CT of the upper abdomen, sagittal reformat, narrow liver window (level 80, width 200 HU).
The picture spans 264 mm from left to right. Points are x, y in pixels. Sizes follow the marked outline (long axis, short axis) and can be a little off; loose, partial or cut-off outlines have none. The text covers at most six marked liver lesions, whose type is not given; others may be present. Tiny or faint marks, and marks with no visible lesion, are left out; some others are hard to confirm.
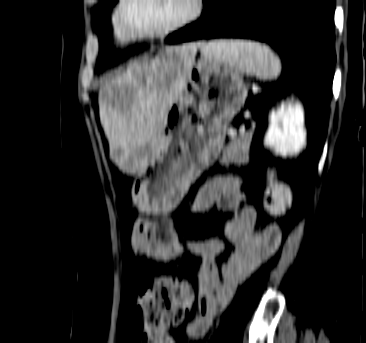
FINDINGS: This plane shows three marked areas, which belong to two liver lesions. (1) Large faintly hypoattenuating lesion, in the left liver lobe, at (160, 68). (2a) Hypoattenuating part in the left lobe, at (145, 151). (2b) Hypoattenuating part in the left hepatic lobe, at (118, 152). Lesion 1 measures about 85 HU against about 100 HU in the liver around it. It could be a cluster of lesions or two adjacent lesions that have merged.
Conclusion: Multiple liver lesions in the left lobe. All are hypoattenuating to the liver.